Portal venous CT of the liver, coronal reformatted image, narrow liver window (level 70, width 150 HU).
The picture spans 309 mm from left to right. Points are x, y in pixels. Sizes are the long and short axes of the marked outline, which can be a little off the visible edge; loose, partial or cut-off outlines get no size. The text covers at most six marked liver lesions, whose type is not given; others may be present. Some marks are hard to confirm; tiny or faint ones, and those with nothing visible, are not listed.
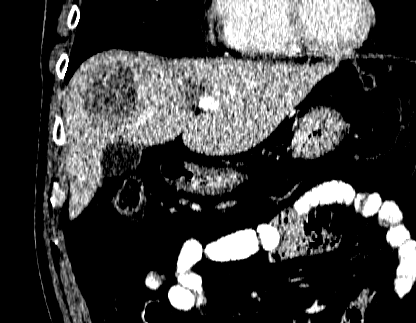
On this image: Two marked liver lesions are seen on this plane. (1) Round hypoattenuating, poorly enhancing lesion, 4.6 x 4.0 cm, in the right liver lobe, at (111, 96). (2) Hypoattenuating, poorly enhancing focal lesion in the liver, at (194, 89). Lesion 1's attenuation is about 50 HU; the adjacent liver is about 90 HU.
IMPRESSION: Multiple liver lesions, up to 4.6 cm here.